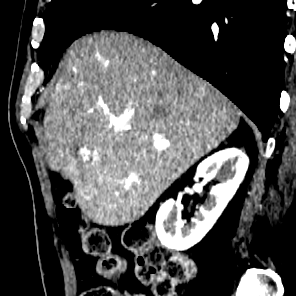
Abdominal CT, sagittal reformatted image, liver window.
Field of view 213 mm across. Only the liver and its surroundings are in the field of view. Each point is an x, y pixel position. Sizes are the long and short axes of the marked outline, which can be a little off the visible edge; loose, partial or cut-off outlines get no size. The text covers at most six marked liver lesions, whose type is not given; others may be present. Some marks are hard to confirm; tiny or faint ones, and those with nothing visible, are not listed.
{"findings": "Hyperattenuating lesion in the liver.", "appearance": "Its attenuation is about 135 HU; the adjacent liver is about 85 HU.", "position": "It lies at (88, 154).", "impression": "Hyperattenuating lesion in the liver on this plane."}